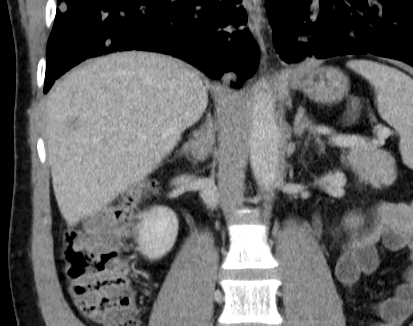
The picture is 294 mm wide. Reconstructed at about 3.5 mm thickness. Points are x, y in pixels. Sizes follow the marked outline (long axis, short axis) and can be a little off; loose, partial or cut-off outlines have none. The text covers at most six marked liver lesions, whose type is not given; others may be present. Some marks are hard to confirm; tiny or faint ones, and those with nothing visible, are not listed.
Abdominal CT, coronal reformatted image, soft-tissue window, W 350 L 50.
On this image: Hypoattenuating lesion in the right liver lobe, about 11 by 10 mm. Its attenuation is about 70 HU; the adjacent liver is about 105 HU. Location on the image: (73, 124).
Summary: Hypoattenuating lesion in the right liver lobe, 1.1 cm on this plane.